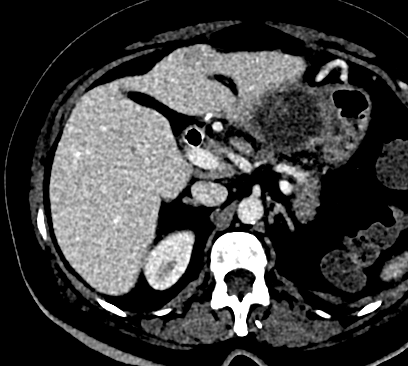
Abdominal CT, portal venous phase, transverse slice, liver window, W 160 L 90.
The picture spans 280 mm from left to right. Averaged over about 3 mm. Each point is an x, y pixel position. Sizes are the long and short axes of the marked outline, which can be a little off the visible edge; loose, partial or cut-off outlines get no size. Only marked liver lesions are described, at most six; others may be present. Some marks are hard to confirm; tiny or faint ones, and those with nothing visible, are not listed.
This slice shows a poorly enhancing, hypoattenuating lesion in the left hepatic lobe, about 5.5 x 4.4 cm. Its attenuation is about 40 HU; the adjacent liver is about 105 HU.